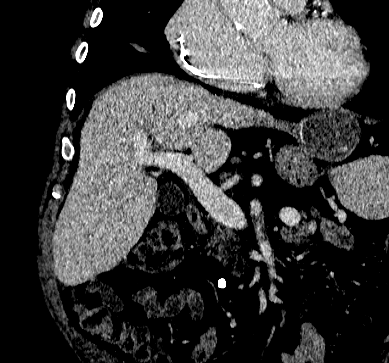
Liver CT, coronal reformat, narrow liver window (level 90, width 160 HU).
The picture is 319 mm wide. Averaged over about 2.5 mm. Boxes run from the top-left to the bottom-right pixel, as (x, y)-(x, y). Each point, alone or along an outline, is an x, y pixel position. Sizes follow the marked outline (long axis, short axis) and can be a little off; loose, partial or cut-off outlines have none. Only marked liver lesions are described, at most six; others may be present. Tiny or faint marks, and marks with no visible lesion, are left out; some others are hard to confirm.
Hypoattenuating mass in the left hepatic lobe, about 56 x 41 mm. It measures about 45 HU against about 100 HU in the liver around it. Location on the image: (294, 111)-(361, 160).